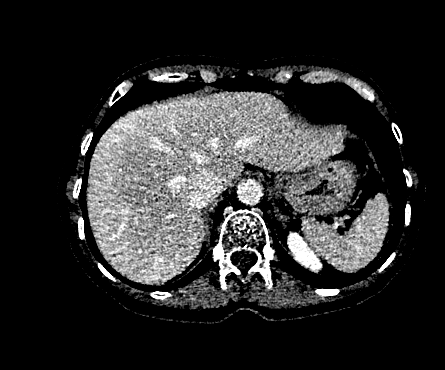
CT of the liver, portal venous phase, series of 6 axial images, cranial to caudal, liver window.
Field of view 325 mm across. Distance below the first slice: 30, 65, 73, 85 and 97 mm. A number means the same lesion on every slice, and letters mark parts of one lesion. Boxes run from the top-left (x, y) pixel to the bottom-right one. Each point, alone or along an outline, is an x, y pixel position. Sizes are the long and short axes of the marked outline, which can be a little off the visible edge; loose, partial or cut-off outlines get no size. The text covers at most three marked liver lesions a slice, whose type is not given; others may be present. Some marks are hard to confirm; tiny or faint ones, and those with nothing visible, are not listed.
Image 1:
No liver lesion is outlined on this slice.
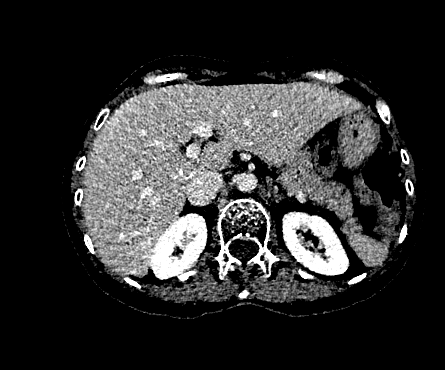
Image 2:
No liver lesion is outlined on this slice.
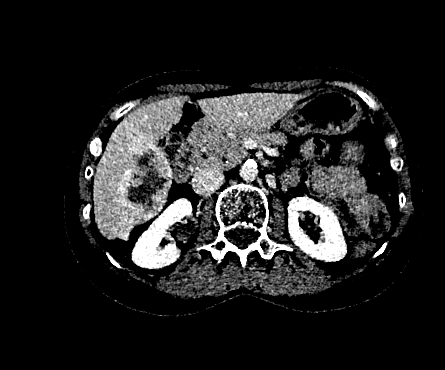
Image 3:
(1) Hypoattenuating mass lesion in the right lobe, about 4.6 x 3.3 cm. Its attenuation is about 80 HU; the adjacent liver is about 120 HU. It is partially enhancing, ranging from about 30 to 135 HU. Its bounding box is (121, 153) to (171, 213).
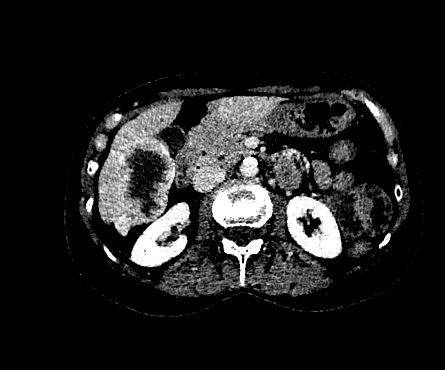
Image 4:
(1) An oval hypoattenuating mass lesion is seen in the right liver lobe; it measures about 5.4 x 3.6 cm on this slice. It measures about 50 HU against about 120 HU in the liver around it. It is partially enhancing. Its bounding box is (120, 143) to (173, 216).
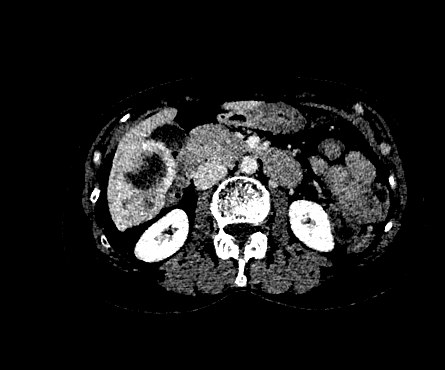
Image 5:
(1) There is a hypoattenuating lesion in the right lobe. It is hypoattenuating to the liver parenchyma by about 30 HU (90 versus 120 HU). It is partially enhancing, ranging from about 25 to 140 HU. It lies at (151, 167).
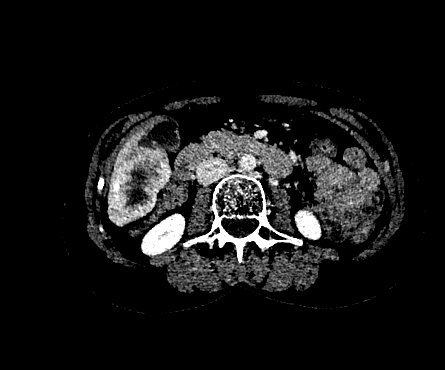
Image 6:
(1) This slice shows an ovoid faintly hypoattenuating mass lesion in the right hepatic lobe, about 5.0 x 3.2 cm. It measures about 95 HU against about 110 HU in the liver around it. It enhances only in part, measuring from about 30 to 140 HU. Position: (117, 151) to (167, 215).
Impression: The scan holds one marked liver lesion in the right lobe.